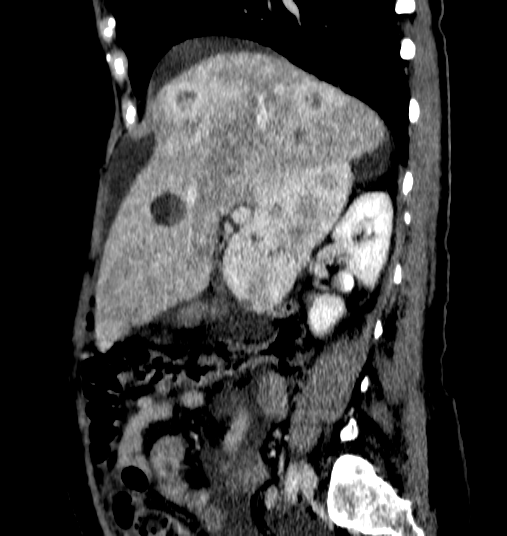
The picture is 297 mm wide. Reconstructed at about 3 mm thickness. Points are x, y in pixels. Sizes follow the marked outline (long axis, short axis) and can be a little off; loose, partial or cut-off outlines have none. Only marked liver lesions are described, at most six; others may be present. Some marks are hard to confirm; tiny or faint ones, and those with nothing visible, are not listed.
Liver CT, portal venous phase, sagittal reformatted image, liver window.
This plane shows at least seven marked liver lesions. (1) Rounded hypoattenuating lesion, 2.1 x 2.0 cm, in the liver, at (167, 209). (2) Slightly hypoattenuating lesion in the liver, at (254, 290). (3) Hypoattenuating focal lesion, in the liver, at (296, 235). This plane passes near its edge. (4) Hypoattenuating lesion in the liver, at (185, 99). (5) 0.7 cm hypoattenuating lesion in the liver, at (299, 134). (6) Hypoattenuating lesion in the liver, at (249, 238). Lesion 5 is too small to characterize. Lesion 1 measures about 25 HU against about 100 HU in the liver around it. It is well circumscribed.